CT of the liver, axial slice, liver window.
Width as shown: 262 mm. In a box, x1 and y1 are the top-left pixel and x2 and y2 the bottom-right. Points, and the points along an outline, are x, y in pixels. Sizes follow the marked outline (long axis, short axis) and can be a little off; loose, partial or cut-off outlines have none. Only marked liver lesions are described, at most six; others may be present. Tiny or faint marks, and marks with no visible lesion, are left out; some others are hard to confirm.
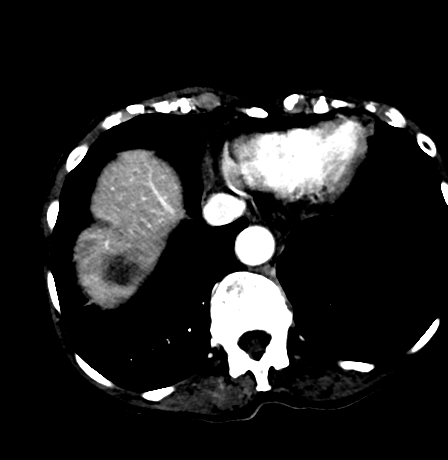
Hypoattenuating lesion in the right hepatic lobe. This slice passes near its upper end. It is hypoattenuating to the liver parenchyma by about 55 HU (60 versus 115 HU). Position: (119, 272).